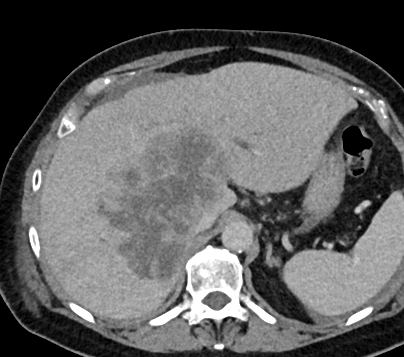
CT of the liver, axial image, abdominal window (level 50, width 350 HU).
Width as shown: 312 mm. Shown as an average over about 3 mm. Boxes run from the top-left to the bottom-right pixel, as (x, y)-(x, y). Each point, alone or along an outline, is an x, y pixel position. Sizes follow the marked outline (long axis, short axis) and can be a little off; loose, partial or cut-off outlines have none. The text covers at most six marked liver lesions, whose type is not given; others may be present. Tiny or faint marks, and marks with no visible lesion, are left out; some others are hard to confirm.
Findings: This slice shows a hypoattenuating mass lesion in the liver, about 12.4 x 8.2 cm. Its attenuation is about 45 HU; the adjacent liver is about 90 HU. It is heterogeneous, ranging from about 25 to 80 HU. Its outline runs through (183, 127) (197, 128) (218, 142) (227, 158) (227, 176) (221, 186) (220, 197) (203, 211) (183, 237) (184, 253) (177, 271) (168, 279) (141, 278) (132, 271) (117, 250) (122, 233) (98, 213) (97, 204) (111, 185) (108, 172) (138, 167) (141, 156) (154, 136).
Conclusion: Hypoattenuating mass lesion in the liver, up to 12.4 cm here.